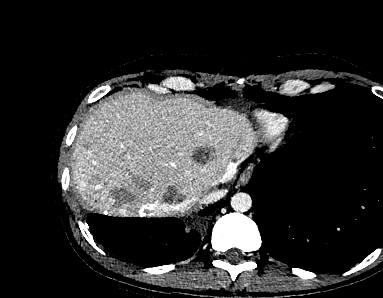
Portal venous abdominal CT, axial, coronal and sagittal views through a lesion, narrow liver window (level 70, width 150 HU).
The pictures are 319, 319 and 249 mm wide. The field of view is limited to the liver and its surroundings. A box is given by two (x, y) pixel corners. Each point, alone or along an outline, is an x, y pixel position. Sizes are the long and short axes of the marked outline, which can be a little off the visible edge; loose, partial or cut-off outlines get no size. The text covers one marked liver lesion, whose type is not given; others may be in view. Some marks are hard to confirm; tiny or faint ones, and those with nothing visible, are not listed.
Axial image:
This slice shows a hypoattenuating, poorly enhancing lesion in the liver, about 22 by 16 mm. It is hypoattenuating to the liver parenchyma by about 45 HU (50 versus 95 HU). Its bounding box is (192, 146)-(217, 164).
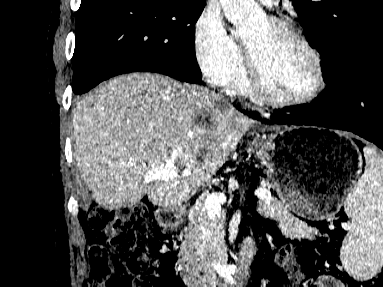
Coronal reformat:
36 by 21 mm overall. Its outline runs through (219, 98) (224, 98) (225, 100) (228, 101) (230, 104) (230, 108) (226, 112) (216, 114) (217, 121) (216, 127) (213, 130) (205, 130) (204, 128) (195, 126) (192, 120) (195, 112) (201, 108) (211, 109) (213, 103).
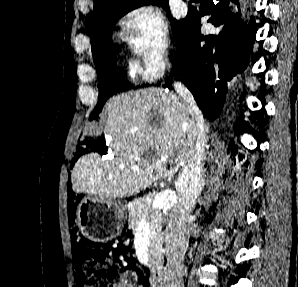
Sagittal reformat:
19 by 16 mm. Position: (146, 108)-(164, 130).
IMPRESSION: The lesion spans 33 mm transverse, 18 mm anteroposterior and 27 mm craniocaudal, volume about 5.1 mL.